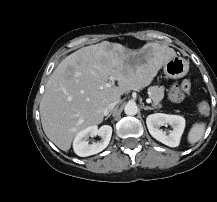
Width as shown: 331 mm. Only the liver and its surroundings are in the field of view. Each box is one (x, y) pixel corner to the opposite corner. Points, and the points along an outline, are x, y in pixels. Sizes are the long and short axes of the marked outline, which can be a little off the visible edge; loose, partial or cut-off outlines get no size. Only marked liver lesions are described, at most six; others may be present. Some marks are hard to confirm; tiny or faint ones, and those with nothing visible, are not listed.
Portal venous CT of the liver, axial slice, abdominal window (level 50, width 350 HU).
- Findings: Two focal liver lesions are marked on this slice. (1) Large hypoattenuating mass lesion, mostly in the left hepatic lobe, abutting the liver capsule, at (129, 60). (2) Hypoattenuating focal lesion, in the right hepatic lobe, anteriorly, at (70, 70). It is larger on the slices above.
- Appearance: Lesion 1's attenuation is about 65 HU; the adjacent liver is about 95 HU. Its outline is notched, as when neighboring lesions touch.
- Impression: Two liver lesions in both lobes on this slice.